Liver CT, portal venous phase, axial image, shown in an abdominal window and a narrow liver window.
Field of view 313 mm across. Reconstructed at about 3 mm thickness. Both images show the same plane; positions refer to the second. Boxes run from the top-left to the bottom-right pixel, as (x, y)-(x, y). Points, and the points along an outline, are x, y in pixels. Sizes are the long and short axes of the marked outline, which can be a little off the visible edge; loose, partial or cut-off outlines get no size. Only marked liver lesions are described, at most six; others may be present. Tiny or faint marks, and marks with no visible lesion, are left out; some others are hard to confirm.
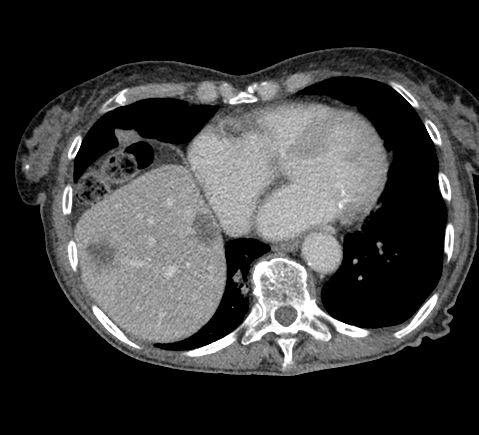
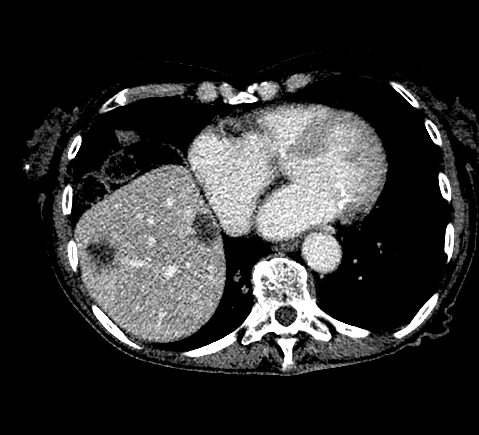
Two marked liver lesions are seen on this slice. (1) Round hypoattenuating, poorly enhancing lesion, 2.1 x 2.0 cm, in the right lobe, outline (102, 239) (108, 240) (115, 247) (116, 256) (111, 266) (97, 269) (88, 261) (86, 247) (88, 244). (2) 2.3 x 1.6 cm ovoid hypoattenuating, poorly enhancing focal lesion in the right hepatic lobe, outline (198, 213) (208, 214) (216, 222) (218, 235) (216, 240) (210, 245) (199, 242) (194, 235) (192, 222) (195, 215). Lesion 1 measures about 40 HU against about 95 HU in the liver around it.